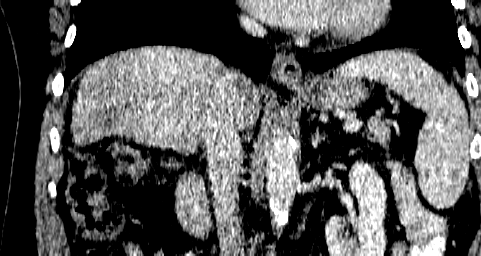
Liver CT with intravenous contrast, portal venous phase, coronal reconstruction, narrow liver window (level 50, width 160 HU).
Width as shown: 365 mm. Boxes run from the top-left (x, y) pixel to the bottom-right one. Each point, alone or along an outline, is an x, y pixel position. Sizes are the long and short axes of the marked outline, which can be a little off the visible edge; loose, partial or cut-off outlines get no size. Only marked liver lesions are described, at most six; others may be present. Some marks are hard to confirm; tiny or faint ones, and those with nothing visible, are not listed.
On this image: There is a hypoattenuating lesion in the right liver lobe, measuring about 25 by 20 mm. Its attenuation is about 45 HU; the adjacent liver is about 70 HU. Outline: 99,106 118,106 119,108 121,108 121,110 123,111 123,118 121,123 119,123 116,128 110,128 109,131 103,131 102,128 97,128 96,126 94,126 92,116 95,108 98,108.
IMPRESSION: Hypoattenuating lesion in the right liver lobe, up to 2.5 cm here.